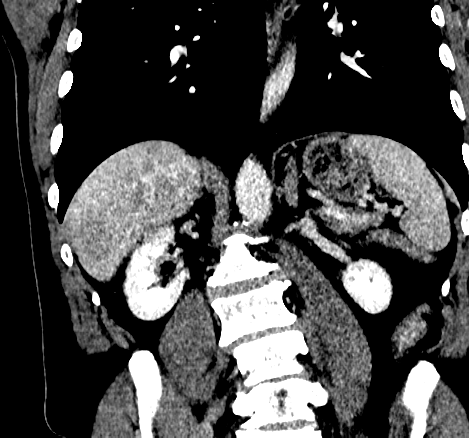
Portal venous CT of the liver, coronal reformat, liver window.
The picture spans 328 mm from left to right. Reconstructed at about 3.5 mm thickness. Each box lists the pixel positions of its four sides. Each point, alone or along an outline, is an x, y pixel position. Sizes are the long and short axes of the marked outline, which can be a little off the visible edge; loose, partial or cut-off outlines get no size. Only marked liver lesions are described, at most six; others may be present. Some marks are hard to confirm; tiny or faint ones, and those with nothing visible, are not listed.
Findings: A rounded faintly hypoattenuating lesion is seen in the right liver lobe; it measures about 29 x 24 mm on this plane. It is hypoattenuating to the liver parenchyma by about 15 HU (90 versus 105 HU). Its edge follows (89, 220) (100, 222) (112, 237) (114, 249) (113, 252) (105, 258) (91, 258) (90, 256) (84, 254) (79, 248) (77, 238) (78, 232) (81, 227).
IMPRESSION: Rounded faintly hypoattenuating lesion in the right liver lobe, 2.9 cm on this plane.